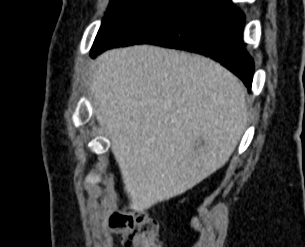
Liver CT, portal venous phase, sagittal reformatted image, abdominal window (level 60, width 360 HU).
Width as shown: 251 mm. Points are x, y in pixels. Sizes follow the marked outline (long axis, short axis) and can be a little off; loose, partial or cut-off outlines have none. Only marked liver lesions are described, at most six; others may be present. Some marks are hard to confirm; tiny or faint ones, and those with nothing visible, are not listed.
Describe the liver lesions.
A hypoattenuating, poorly enhancing lesion is seen in the right lobe.
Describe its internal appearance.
It is hypoattenuating to the liver parenchyma by about 30 HU (60 versus 90 HU).
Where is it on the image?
Position: (200, 145).